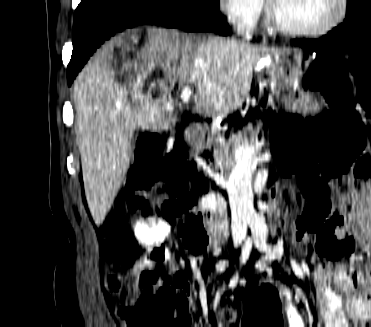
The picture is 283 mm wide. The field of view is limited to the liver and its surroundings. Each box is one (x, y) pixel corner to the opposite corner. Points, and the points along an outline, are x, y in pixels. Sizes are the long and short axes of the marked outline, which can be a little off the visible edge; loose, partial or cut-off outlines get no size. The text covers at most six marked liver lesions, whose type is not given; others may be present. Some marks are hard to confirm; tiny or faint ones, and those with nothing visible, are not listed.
CT of the liver, portal venous phase, coronal reformatted image, liver window.
Large hypoattenuating lesion in the right lobe. Its attenuation is about 80 HU; the adjacent liver is about 115 HU. It shows heterogeneous contrast enhancement, from about 45 to 110 HU. Its outline is notched, as when neighboring lesions touch. Location on the image: (129, 60).